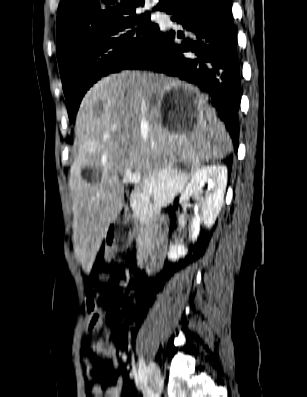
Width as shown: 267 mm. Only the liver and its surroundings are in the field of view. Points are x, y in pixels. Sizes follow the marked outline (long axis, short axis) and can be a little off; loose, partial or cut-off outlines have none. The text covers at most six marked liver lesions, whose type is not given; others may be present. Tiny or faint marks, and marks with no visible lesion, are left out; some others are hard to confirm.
CT of the liver with intravenous contrast, portal venous phase, sagittal reformatted image, narrow liver window (level 80, width 200 HU).
{"findings": "This plane shows four marked areas, which belong to three liver lesions. (1a) Large lobulated part with heterogeneous contrast enhancement, in the right liver lobe, at (165, 184). (1b) Hypoattenuating, poorly enhancing part, 45 x 36 mm, in the right lobe, at (179, 110). (2) Round poorly enhancing, hypoattenuating focal lesion, 20 x 17 mm, in the liver, at (92, 174). (3) 13 x 9 mm hypoattenuating lesion in the liver, at (98, 107).", "appearance": "Part 1a ranges from about 60 to 150 HU. Its outline is notched, as when neighboring lesions touch.", "impression": "Multiple liver lesions."}